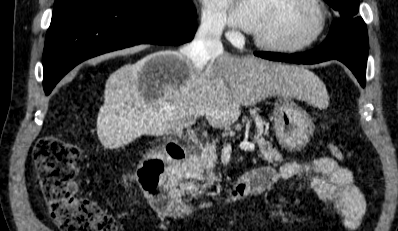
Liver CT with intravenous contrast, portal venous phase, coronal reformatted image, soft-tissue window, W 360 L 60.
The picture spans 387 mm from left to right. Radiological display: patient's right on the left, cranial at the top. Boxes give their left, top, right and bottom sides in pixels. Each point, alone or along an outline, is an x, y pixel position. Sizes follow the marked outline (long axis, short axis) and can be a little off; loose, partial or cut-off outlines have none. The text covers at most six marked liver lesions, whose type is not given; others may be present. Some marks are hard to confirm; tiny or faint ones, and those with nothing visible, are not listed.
Description: There is a hypoattenuating lesion in the liver, measuring about 57 by 40 mm. It measures about 25 HU against about 110 HU in the liver around it. Its bounding box is left=138, top=53, right=190, bottom=102.
Summary: Hypoattenuating lesion in the liver, up to 5.7 cm here.